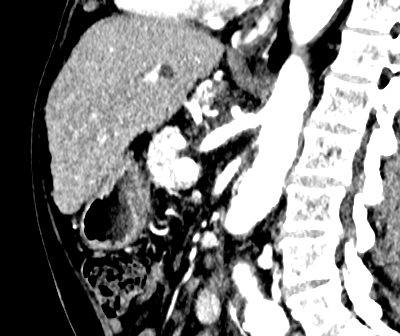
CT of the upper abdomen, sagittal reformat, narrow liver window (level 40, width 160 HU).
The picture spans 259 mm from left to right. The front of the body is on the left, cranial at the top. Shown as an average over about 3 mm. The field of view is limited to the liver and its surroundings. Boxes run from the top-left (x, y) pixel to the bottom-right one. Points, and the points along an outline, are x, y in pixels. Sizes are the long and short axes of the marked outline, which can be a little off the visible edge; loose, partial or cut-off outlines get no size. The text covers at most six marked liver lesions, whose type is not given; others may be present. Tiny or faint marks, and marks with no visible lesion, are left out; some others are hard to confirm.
Rounded hypoattenuating lesion in the left liver lobe, about 1.1 x 1.0 cm. It is hypoattenuating to the liver parenchyma by about 55 HU (15 versus 70 HU). Its outline runs through 162,65 170,66 173,72 172,78 162,78 159,75 159,69.